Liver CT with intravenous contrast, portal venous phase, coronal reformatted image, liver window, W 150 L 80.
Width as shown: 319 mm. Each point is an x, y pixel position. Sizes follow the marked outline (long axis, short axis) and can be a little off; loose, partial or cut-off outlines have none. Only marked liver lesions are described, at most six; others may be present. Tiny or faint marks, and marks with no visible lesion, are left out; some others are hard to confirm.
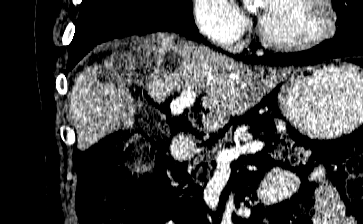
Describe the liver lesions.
This plane shows a large lobulated poorly enhancing, hypoattenuating lesion mostly in the right hepatic lobe.
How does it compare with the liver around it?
It measures about 55 HU against about 95 HU in the liver around it. Its outline is notched, as when neighboring lesions touch.
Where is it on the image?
Location on the image: (135, 67).